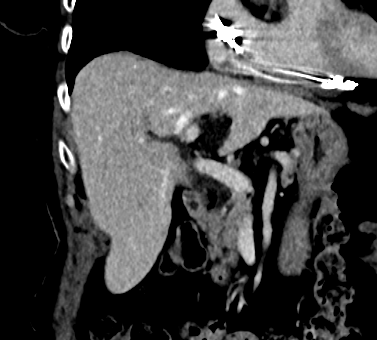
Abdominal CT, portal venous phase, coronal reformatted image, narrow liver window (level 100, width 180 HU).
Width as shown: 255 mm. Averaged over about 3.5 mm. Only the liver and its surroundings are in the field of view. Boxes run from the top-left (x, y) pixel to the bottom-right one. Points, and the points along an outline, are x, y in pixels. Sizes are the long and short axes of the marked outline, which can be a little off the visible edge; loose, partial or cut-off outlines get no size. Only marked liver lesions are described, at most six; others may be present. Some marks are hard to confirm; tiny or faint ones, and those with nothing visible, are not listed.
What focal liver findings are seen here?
A hypoattenuating focal lesion is seen in the liver; it measures about 2.8 x 2.2 cm on this plane.
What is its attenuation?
It measures about 15 HU against about 115 HU in the liver around it. Its margin is well defined.
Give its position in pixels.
Its bounding box is (198, 112) to (230, 151).